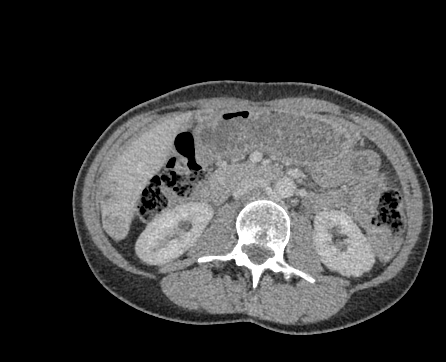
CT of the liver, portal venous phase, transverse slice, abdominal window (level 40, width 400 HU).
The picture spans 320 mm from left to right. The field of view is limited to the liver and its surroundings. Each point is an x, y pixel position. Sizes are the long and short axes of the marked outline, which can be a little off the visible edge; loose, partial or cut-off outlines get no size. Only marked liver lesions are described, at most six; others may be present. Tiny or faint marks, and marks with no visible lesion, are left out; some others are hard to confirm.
Description: Two marked liver lesions are seen on this slice. (1) Hypoattenuating lesion, 16 x 13 mm, in the right liver lobe, posteriorly, at (114, 225). (2) Hypoattenuating lesion, in the right liver lobe, at (108, 196). This slice passes near its lower end. Lesion 1 is hypoattenuating to the liver parenchyma by about 25 HU (75 versus 100 HU).
Impression: Multiple liver lesions in the right lobe, up to 1.6 cm here.